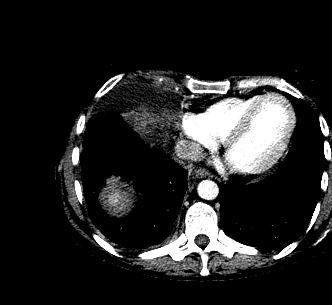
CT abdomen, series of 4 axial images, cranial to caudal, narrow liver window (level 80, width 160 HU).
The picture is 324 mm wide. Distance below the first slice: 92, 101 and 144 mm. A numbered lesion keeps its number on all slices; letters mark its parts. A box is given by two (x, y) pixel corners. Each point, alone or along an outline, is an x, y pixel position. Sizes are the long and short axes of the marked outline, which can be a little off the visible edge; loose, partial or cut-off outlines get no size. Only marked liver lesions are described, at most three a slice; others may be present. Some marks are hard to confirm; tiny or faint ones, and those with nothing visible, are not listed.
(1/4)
(1) A hyperattenuating lesion is seen in the right hepatic lobe, posteriorly; it measures about 12 x 11 mm on this slice. It measures about 95 HU against about 60 HU in the liver around it. Position: (109, 195)-(120, 205).
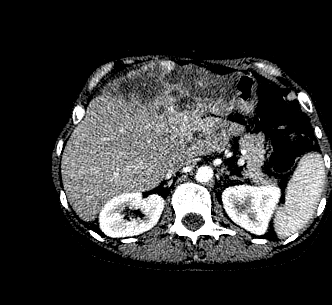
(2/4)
Two marked liver lesions are seen on this slice. (2) Lobulated hypoattenuating mass, 119 x 41 mm overall, mainly in the left lobe, within (108, 67)-(229, 111). (3) Hypoattenuating lesion, in the liver, at (201, 137). Lesion 2's attenuation is about 50 HU; the adjacent liver is about 85 HU. It could be a cluster of lesions or two adjacent lesions that have merged.
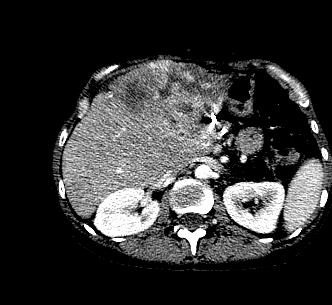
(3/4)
This slice shows at least two marked areas that join into one lesion outside it. (2a) Large hypoattenuating part mostly in the left hepatic lobe, at (135, 93). (2b) Oval hypoattenuating part, 15 x 11 mm, in the left liver lobe, within (178, 102)-(192, 112). Part 2a measures about 60 HU against about 85 HU in the liver around it. It could be a cluster of lesions or two adjacent lesions that have merged.
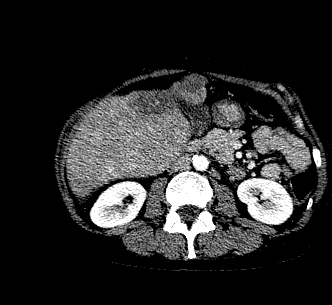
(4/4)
This slice shows two marked liver lesions. (4) Ovoid hypoattenuating mass lesion, 42 x 26 mm, in the liver, subcapsular, within (130, 89)-(172, 116). (5) 26 x 21 mm hypoattenuating focal lesion in the left liver lobe, subcapsular, within (178, 77)-(202, 97). Lesion 4 measures about 55 HU against about 80 HU in the liver around it.
Conclusion: Five marked liver lesions are seen on these slices in both lobes.